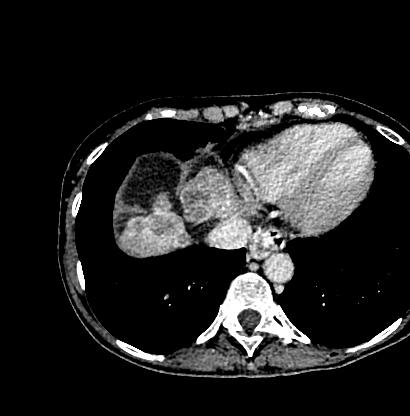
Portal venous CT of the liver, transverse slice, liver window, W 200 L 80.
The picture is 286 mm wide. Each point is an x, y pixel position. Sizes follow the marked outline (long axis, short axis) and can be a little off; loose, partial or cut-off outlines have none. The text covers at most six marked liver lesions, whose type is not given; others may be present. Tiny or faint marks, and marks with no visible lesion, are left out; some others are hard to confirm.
{"findings": "This slice shows a lesion in the liver.", "position": "(180, 210).", "impression": "Lesion in the liver on this slice."}